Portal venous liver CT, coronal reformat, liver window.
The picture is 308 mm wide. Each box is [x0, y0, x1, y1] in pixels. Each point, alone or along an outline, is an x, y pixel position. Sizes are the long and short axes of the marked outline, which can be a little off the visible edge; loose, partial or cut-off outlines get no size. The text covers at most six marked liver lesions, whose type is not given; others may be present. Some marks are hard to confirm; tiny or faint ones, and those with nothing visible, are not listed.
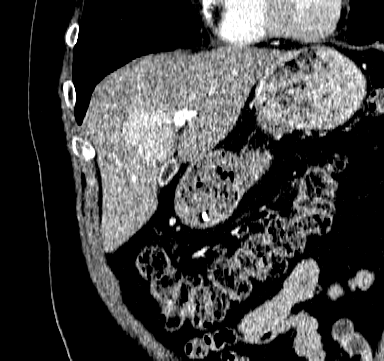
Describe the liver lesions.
This plane shows a hyperattenuating mass in the liver.
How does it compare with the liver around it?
It measures about 115 HU against about 85 HU in the liver around it.
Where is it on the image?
Position: (150, 131).